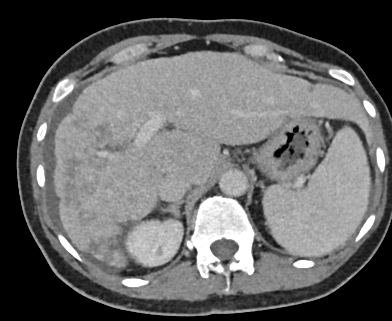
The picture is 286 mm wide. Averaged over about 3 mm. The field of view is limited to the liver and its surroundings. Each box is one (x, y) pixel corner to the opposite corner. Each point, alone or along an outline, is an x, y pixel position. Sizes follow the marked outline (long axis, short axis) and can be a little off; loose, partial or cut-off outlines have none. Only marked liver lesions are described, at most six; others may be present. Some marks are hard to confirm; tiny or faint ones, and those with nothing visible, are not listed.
Portal venous liver CT, axial slice, soft-tissue window, W 400 L 50.
This slice shows at least five marked areas, which belong to at least four liver lesions. (1a) Lobulated hypoattenuating part in the right hepatic lobe, at (73, 167). (1b) 1.3 x 1.2 cm rounded hypoattenuating part in the right lobe, outline 101,125 106,125 110,133 109,138 103,141 98,140 95,135 96,128. (2) Hypoattenuating, poorly enhancing lesion, in the right lobe, toward the back, at (95, 246). (3) Hypoattenuating lesion, in the right lobe, at (80, 121). (4) Hypoattenuating lesion in the right lobe, posteriorly, at (85, 221). Part 1a's attenuation is about 75 HU; the adjacent liver is about 95 HU. It could be a cluster of lesions or two adjacent lesions that have merged.